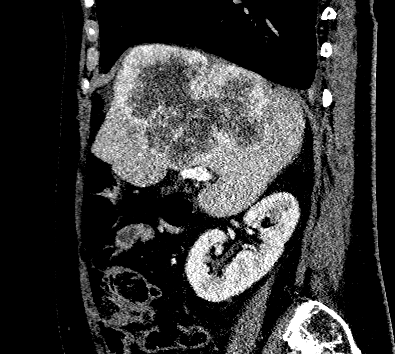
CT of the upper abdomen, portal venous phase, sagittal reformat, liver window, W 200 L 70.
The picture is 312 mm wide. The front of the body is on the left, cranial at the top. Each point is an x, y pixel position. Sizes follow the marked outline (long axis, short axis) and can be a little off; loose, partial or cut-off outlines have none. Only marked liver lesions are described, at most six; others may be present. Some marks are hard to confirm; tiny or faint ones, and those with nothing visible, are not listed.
Description: This plane shows a large lobulated hypoattenuating lesion in the liver, subcapsular. It measures about 55 HU against about 95 HU in the liver around it. It enhances only in part, measuring from about 15 to 125 HU. It may consist of adjoining lesions. Position: (164, 86).
Conclusion: Large lobulated hypoattenuating lesion in the liver.